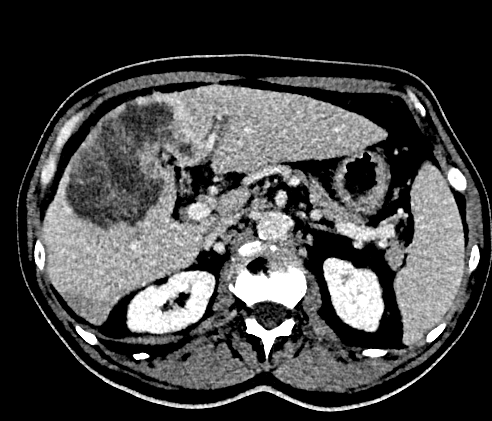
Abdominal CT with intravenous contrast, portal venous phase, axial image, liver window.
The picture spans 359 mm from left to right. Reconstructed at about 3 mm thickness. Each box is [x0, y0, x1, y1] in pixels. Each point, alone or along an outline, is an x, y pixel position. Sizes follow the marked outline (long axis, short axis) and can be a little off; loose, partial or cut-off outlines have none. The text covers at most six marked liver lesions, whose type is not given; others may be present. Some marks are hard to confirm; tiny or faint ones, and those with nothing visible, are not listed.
Description: This slice shows two marked areas that join into one lesion outside it. (1a) Poorly enhancing, hypoattenuating part, 10.3 x 6.7 cm, mostly in the right hepatic lobe, outline 150,103 163,104 172,114 168,128 172,132 173,140 150,147 141,156 145,164 152,166 154,175 163,180 163,187 157,201 134,225 118,222 103,228 78,216 66,197 71,167 78,152 93,140 103,120 133,106. (1b) 1.2 x 0.9 cm ovoid hypoattenuating part in the liver, outline 180,143 185,143 190,146 190,155 182,154 178,150 178,145. Part 1a's attenuation is about 40 HU; the adjacent liver is about 90 HU.